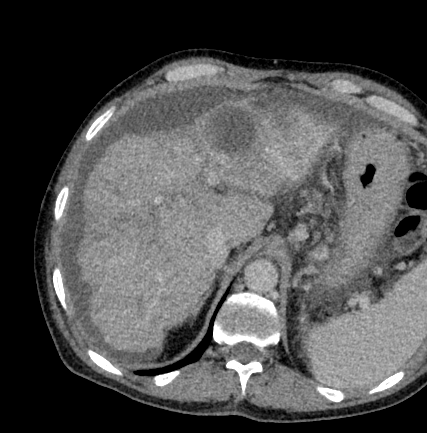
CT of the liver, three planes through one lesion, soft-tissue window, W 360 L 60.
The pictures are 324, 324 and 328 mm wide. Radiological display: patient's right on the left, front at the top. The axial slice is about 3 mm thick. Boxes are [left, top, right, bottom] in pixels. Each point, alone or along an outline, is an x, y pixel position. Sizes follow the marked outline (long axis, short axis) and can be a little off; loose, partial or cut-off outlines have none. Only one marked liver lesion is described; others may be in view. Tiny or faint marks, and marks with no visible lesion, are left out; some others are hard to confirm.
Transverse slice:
This slice shows a round hypoattenuating lesion in the left hepatic lobe, about 4.1 x 3.8 cm. It measures about 25 HU against about 70 HU in the liver around it. Location on the image: [205, 105, 255, 155].
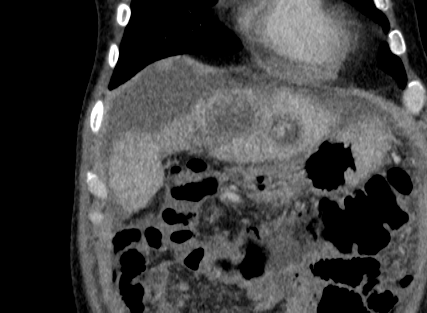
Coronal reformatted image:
4.8 x 3.8 cm. Location on the image: [203, 91, 255, 145].
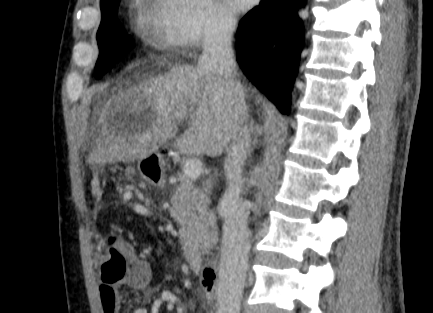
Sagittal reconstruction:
4.2 x 3.8 cm. Position: [105, 88, 155, 142].
Impression: The lesion has a longest axial diameter of 42 mm over all slices, spans 46 mm from top to bottom and holds about 32 mL.